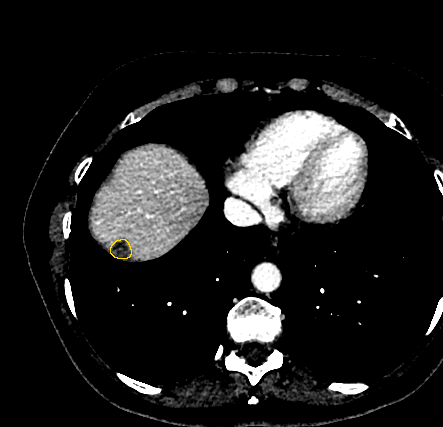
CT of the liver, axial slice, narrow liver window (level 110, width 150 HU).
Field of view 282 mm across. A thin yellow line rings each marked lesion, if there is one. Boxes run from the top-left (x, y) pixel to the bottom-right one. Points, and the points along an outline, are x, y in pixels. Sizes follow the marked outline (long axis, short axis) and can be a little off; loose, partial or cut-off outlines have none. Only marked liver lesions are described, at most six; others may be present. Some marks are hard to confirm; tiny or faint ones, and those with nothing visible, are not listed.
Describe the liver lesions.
There is a hypoattenuating focal lesion in the right lobe, measuring about 13 x 12 mm.
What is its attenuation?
It measures about 60 HU against about 130 HU in the liver around it. It is well defined.